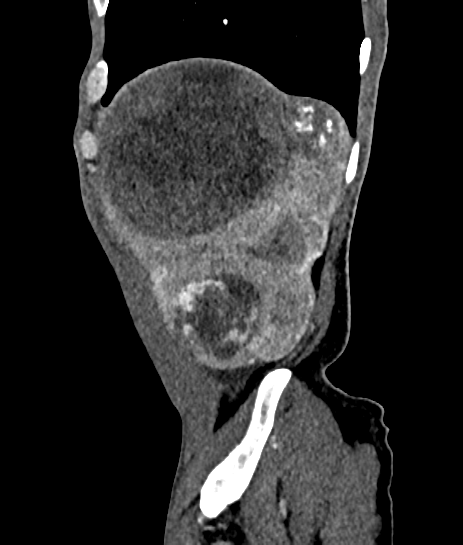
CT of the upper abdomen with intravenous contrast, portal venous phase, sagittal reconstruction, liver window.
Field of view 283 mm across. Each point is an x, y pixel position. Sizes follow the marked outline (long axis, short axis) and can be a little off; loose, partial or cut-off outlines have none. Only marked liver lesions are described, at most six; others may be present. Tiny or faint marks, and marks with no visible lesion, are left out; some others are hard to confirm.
Description: At least four marked liver lesions are seen on this plane. (1) Large hypoattenuating, poorly enhancing mass lesion in the right hepatic lobe, abutting the liver capsule, at (191, 147). (2) 59 x 53 mm mass with heterogeneous enhancement in the right hepatic lobe, at (219, 314). (3) Hypoattenuating mass, in the right hepatic lobe, at (293, 238). (4) Mildly hypoattenuating lesion, in the right lobe, at (288, 313). Lesion 1 measures about 45 HU against about 90 HU in the liver around it.
Impression: Multiple liver lesions in the right lobe.